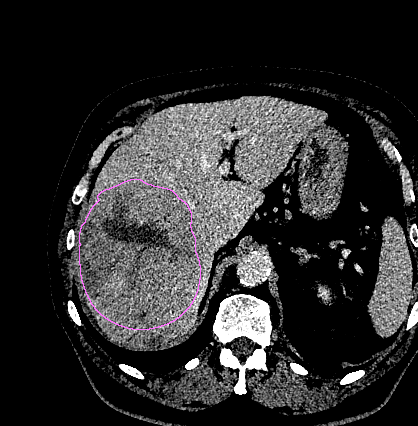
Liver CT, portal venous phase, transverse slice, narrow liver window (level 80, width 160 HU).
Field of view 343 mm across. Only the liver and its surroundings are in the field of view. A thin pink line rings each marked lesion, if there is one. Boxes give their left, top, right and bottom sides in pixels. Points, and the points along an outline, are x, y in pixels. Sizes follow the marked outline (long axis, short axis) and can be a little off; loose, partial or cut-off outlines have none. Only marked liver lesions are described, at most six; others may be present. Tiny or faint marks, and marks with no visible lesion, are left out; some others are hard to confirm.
Findings: This slice shows a slightly hypoattenuating mass lesion mostly in the right hepatic lobe, about 12.3 x 9.7 cm. Its attenuation is about 70 HU; the adjacent liver is about 85 HU.
IMPRESSION: Slightly hypoattenuating mass lesion, 12.3 cm, mostly in the right hepatic lobe.